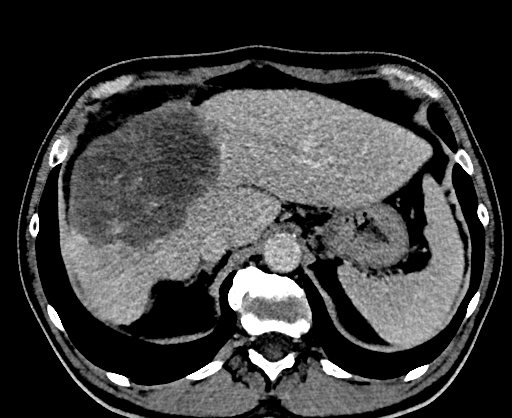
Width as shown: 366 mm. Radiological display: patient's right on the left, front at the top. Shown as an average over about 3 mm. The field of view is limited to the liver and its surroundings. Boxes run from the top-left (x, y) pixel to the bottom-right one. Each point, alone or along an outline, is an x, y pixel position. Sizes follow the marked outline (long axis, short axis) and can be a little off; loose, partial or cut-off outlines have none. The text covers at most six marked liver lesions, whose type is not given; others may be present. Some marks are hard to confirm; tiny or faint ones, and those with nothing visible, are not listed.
Portal venous liver CT, axial image, liver window.
FINDINGS: An ovoid poorly enhancing, hypoattenuating lesion is seen mainly in the right lobe, subcapsular; it measures about 121 by 86 mm on this slice. Its attenuation is about 40 HU; the adjacent liver is about 90 HU. Its edge follows 177,107 194,111 211,132 218,150 218,170 214,182 189,204 186,208 183,224 168,235 158,237 141,247 132,247 122,243 101,246 91,244 69,221 75,179 74,168 77,161 94,143 120,124 135,117.
Impression: Ovoid poorly enhancing, hypoattenuating lesion, 12.1 cm, mainly in the right lobe.